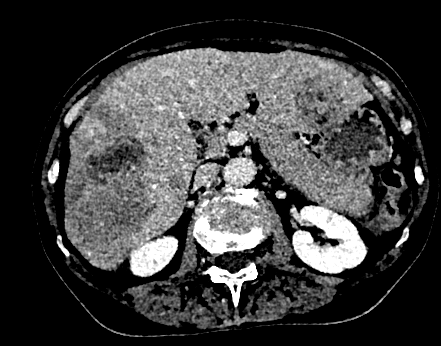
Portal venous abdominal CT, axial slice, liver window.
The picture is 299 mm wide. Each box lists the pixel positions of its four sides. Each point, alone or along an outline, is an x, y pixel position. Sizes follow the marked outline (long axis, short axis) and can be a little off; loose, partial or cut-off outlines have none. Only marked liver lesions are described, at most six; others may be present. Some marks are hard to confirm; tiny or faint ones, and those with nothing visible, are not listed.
FINDINGS: Three marked liver lesions are seen on this slice. (1) Large hypoattenuating mass, in the right hepatic lobe, at (117, 159). It is larger on the slices above. (2) 38 by 34 mm round hypoattenuating mass lesion in the left hepatic lobe, outline (316, 75) (325, 76) (336, 82) (338, 85) (338, 91) (342, 100) (344, 112) (339, 122) (333, 127) (322, 129) (309, 127) (304, 124) (296, 114) (295, 97) (300, 84) (306, 78). (3) Rounded hypoattenuating focal lesion, 11 by 10 mm, in the liver, outline (174, 175) (180, 176) (184, 181) (183, 186) (180, 188) (173, 188) (169, 183) (170, 178). Lesion 1 measures about 65 HU against about 85 HU in the liver around it. Its outline is notched, as when neighboring lesions touch.
Impression: Three liver lesions in both lobes on this slice. All are hypoattenuating to the liver.